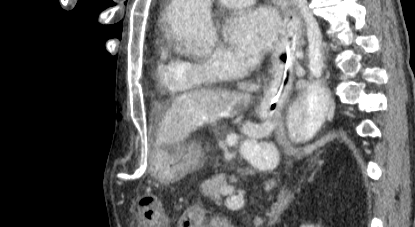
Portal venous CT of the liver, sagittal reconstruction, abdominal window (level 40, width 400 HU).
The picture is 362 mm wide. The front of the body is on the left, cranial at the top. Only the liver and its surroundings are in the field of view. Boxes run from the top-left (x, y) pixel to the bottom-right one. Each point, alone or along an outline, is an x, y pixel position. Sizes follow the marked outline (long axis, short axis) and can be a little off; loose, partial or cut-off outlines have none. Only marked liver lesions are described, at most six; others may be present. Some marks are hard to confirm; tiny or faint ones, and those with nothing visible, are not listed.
FINDINGS: Oval hypoattenuating focal lesion in the liver, about 13 by 8 mm. It is hypoattenuating to the liver parenchyma by about 60 HU (40 versus 100 HU). Its outline runs through 235,102 245,102 244,108 241,108 240,110 235,110 234,108 232,108 232,105 234,105.
Conclusion: Oval hypoattenuating focal lesion, 1.3 cm, in the liver.